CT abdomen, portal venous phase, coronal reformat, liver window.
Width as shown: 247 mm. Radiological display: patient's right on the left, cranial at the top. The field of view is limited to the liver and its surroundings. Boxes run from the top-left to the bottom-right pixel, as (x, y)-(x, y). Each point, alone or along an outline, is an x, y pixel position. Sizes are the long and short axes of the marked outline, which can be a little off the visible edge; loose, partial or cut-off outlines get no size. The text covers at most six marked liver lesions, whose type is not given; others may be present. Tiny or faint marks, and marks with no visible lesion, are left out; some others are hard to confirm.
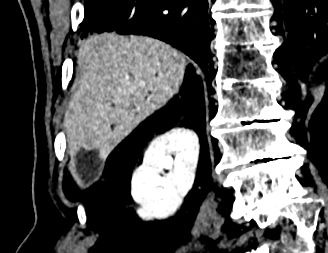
Rounded hypoattenuating lesion in the right liver lobe, abutting the liver capsule, about 2.7 x 2.3 cm. It is hypoattenuating to the liver parenchyma by about 85 HU (15 versus 100 HU). Its bounding box is (75, 149)-(102, 182).